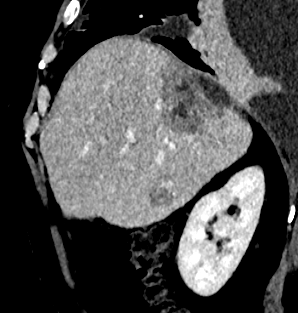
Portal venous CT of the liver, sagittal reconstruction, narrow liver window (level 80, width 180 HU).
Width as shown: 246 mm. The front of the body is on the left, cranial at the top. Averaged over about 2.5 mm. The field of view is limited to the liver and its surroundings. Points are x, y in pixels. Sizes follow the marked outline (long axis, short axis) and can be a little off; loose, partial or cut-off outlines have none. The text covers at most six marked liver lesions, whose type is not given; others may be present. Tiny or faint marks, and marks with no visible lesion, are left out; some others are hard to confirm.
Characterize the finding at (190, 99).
Round hypoattenuating mass in the right lobe, abutting the liver capsule, about 64 by 61 mm. It measures about 65 HU against about 105 HU in the liver around it. It enhances only in part, measuring from about 25 to 90 HU.
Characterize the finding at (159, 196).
Round hypoattenuating focal lesion in the right liver lobe, about 21 by 18 mm. Its attenuation is about 80 HU; the adjacent liver is about 105 HU.